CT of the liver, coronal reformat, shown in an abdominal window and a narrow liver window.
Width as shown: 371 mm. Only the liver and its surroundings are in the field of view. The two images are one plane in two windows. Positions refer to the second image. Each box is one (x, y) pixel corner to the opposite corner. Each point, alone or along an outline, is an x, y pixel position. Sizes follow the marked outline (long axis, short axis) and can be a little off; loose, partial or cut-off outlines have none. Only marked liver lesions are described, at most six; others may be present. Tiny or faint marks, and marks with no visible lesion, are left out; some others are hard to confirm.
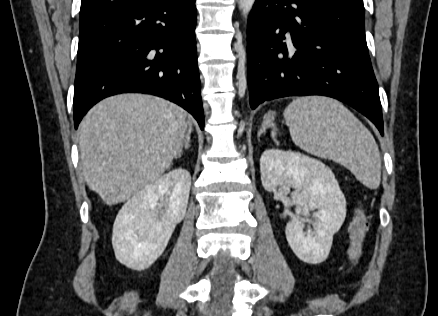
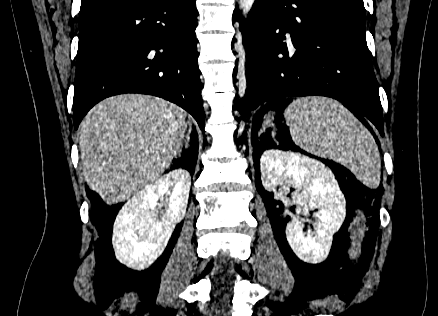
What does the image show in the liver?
There is a hypoattenuating lesion in the right liver lobe.
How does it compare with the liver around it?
Its attenuation is about 70 HU; the adjacent liver is about 90 HU.
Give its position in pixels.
Position: (114, 192).